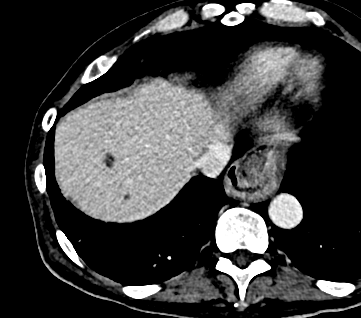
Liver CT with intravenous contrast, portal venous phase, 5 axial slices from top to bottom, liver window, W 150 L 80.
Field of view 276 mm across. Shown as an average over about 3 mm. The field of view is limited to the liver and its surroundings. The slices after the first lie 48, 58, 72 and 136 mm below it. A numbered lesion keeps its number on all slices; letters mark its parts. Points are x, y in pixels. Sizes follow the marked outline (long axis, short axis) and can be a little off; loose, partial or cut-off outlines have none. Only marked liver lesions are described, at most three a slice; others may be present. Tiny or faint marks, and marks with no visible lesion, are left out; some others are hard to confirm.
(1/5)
Two marked liver lesions are seen on this slice. (1) 0.9 x 0.7 cm hypoattenuating lesion in the right lobe, at (109, 160). (2) 0.5 cm hypoattenuating focal lesion in the right lobe, at (127, 196). Lesion 2 is too small to characterize.
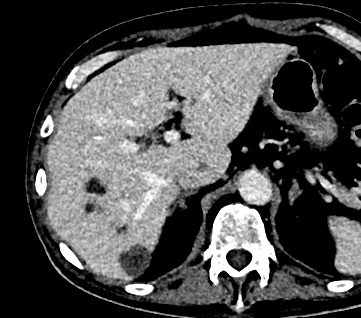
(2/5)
This slice shows five marked liver lesions. (3) 2.5 x 2.3 cm poorly enhancing, hypoattenuating lesion in the right liver lobe, posteriorly, subcapsular, at (134, 261). (4) 1.7 x 1.2 cm hypoattenuating lesion in the right liver lobe, at (94, 185). (5) Hypoattenuating lesion in the right liver lobe, at (90, 207). This slice passes near its lower end. Lesion 3 measures about 40 HU against about 105 HU in the liver around it.
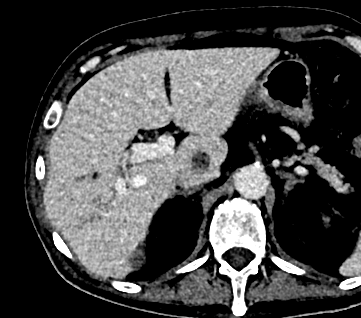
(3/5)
This slice shows three marked liver lesions. (6) 1.7 x 1.5 cm rounded hypoattenuating, poorly enhancing lesion in the liver, at (200, 161). (3) Oval hypoattenuating, poorly enhancing lesion, in the right hepatic lobe, toward the back, subcapsular, at (136, 258). It is larger on the slices above. (7) Hypoattenuating lesion, 0.6 cm, in the right hepatic lobe, at (95, 175). At this size, lesion 7 is too small to characterize. Lesion 6's attenuation is about 45 HU; the adjacent liver is about 100 HU.
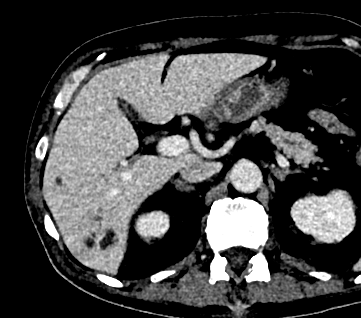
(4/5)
This slice shows three marked liver lesions. (8) 1.6 x 1.2 cm oval hypoattenuating lesion in the right liver lobe, posteriorly, at (109, 238). (9) Hypoattenuating lesion, 0.8 cm, in the right hepatic lobe, toward the back, at (89, 242). (10) Hypoattenuating lesion, 0.7 cm, in the right liver lobe, at (58, 181). At this size, lesion 10 is too small to characterize. Lesion 8's attenuation is about 20 HU; the adjacent liver is about 100 HU. Its margin is well defined.
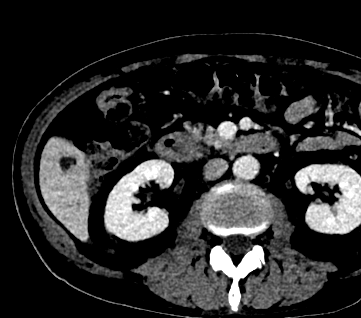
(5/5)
(11) A rounded hypoattenuating lesion is seen in the right hepatic lobe; it measures about 1.5 x 1.2 cm on this slice. It is hypoattenuating to the liver parenchyma by about 80 HU (20 versus 100 HU). It is well circumscribed.
Impression: More than 15 liver lesions are marked in the scan. The largest has a longest axial diameter of 25 mm over all slices, spans 23 mm from top to bottom and holds about 6.6 mL.